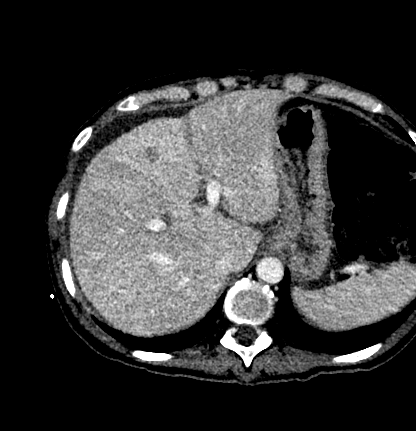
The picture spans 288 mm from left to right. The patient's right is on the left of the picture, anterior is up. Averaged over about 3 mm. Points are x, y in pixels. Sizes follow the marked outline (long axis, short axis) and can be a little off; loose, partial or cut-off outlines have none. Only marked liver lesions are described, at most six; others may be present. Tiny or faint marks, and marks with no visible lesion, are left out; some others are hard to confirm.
Portal venous CT of the liver, axial slice, liver window, W 200 L 100.
There is a hypoattenuating lesion in the liver, measuring about 0.9 x 0.7 cm. Location on the image: (151, 153).